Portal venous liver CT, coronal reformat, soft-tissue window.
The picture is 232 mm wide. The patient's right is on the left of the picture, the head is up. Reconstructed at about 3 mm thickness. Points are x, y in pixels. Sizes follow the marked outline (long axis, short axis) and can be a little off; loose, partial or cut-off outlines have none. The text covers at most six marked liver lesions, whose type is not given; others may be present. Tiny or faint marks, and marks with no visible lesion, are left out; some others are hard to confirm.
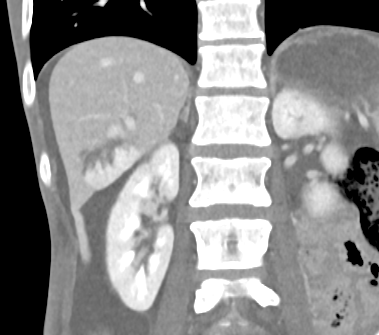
There is a heterogeneously enhancing mass in the right liver lobe. It ranges from about 60 to 200 HU. Position: (102, 166).